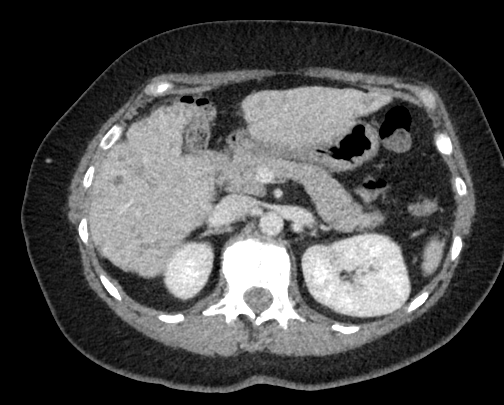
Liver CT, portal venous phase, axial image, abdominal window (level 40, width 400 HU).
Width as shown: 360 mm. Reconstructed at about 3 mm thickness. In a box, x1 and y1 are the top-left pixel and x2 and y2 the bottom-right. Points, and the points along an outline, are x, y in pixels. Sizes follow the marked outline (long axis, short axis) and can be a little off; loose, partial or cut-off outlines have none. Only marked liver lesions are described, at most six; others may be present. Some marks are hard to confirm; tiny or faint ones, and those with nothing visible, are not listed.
Description: A hypoattenuating focal lesion is seen in the right lobe; it measures about 8 mm on this slice. At this size it is too small to characterize. Position: x1=113 y1=175 x2=122 y2=184.
Summary: Hypoattenuating focal lesion in the right lobe, up to 8 mm here.